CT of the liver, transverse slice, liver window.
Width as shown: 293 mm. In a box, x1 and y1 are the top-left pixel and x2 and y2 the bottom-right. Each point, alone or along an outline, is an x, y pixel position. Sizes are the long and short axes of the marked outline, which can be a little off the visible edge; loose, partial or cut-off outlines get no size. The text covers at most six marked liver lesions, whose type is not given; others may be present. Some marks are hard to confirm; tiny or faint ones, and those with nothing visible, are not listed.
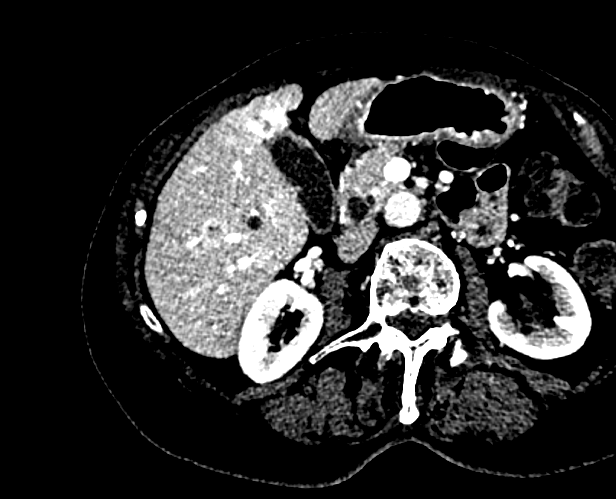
On this image: Three focal liver lesions are marked on this slice. (1) Hyperattenuating focal lesion in the liver, at (270, 121). (2) 7 mm hypoattenuating lesion in the right liver lobe, outline 251,217 259,218 261,224 257,229 251,229 248,226 247,222. (3) Hypoattenuating lesion in the right liver lobe, at (213, 230). At this size, lesion 2 is too small to characterize. Lesion 1 contains markedly hyperattenuating material (over 300 HU) at (275, 117).
IMPRESSION: Multiple liver lesions.